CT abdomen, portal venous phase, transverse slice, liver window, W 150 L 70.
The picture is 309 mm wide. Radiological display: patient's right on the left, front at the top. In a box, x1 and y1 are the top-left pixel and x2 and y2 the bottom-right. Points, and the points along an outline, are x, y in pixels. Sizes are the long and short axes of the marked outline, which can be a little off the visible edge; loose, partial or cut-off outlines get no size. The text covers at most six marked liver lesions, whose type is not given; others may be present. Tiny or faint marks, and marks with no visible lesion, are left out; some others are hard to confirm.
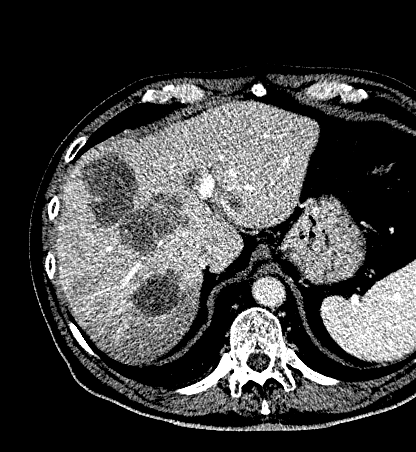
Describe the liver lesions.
This slice shows at least four marked areas, which belong to at least three liver lesions. (1a) Lobulated poorly enhancing, hypoattenuating part mostly in the right hepatic lobe, 89 by 50 mm overall, outline 105,152 115,154 132,169 138,204 147,202 158,193 176,195 181,201 181,212 187,218 187,224 160,240 147,253 122,243 119,224 101,226 91,211 92,199 81,177 81,170 85,163. (1b) 43 by 31 mm poorly enhancing, hypoattenuating part in the right liver lobe, posteriorly, outline 167,270 172,270 179,275 179,284 181,288 188,293 187,298 168,312 160,315 152,316 140,312 131,301 131,295 140,280. (2) Hypoattenuating lesion in the liver, at (194, 178). (3) Ovoid hypoattenuating, poorly enhancing lesion in the left lobe, at (234, 201). It is larger on the slices below.
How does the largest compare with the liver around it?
Part 1a measures about 50 HU against about 95 HU in the liver around it. Its outline is notched, as when neighboring lesions touch.